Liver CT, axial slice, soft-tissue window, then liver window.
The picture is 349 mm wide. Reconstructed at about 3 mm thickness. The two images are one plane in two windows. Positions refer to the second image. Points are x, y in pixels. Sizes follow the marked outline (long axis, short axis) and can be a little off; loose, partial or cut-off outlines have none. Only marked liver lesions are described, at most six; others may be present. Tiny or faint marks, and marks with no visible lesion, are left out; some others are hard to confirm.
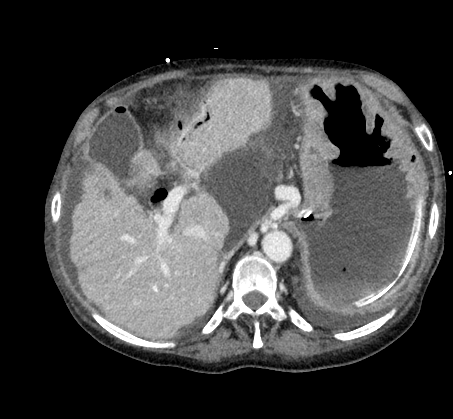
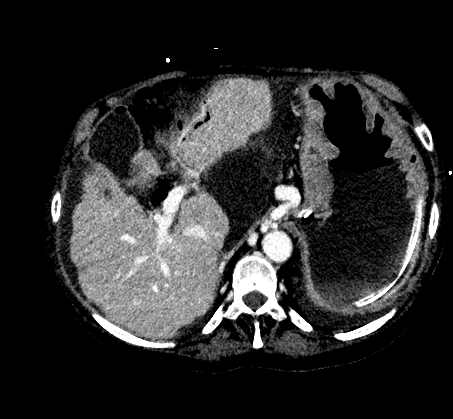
On this image: Hypoattenuating lesion in the right hepatic lobe, about 0.7 cm. At this size it is too small to characterize. Location on the image: (107, 193).
IMPRESSION: Hypoattenuating lesion, 7 mm, in the right hepatic lobe.